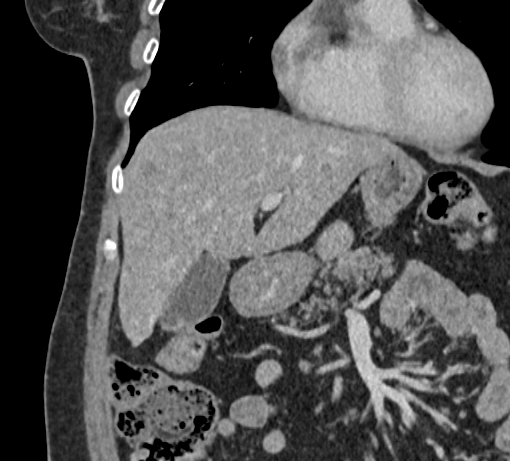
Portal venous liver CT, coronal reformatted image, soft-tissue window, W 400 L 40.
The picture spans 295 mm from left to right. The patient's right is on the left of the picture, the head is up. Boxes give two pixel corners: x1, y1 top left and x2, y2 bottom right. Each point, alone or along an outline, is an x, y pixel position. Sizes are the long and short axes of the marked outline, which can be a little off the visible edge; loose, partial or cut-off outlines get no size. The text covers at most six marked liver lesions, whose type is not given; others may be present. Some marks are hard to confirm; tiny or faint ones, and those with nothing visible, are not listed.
Findings: An ovoid hypoattenuating lesion is seen in the right liver lobe; it measures about 12 by 9 mm on this plane. It measures about 50 HU against about 80 HU in the liver around it. Outline: 143,162 151,162 158,169 157,177 147,179 141,174 140,168.
Impression: Ovoid hypoattenuating lesion, 1.2 cm, in the right liver lobe.